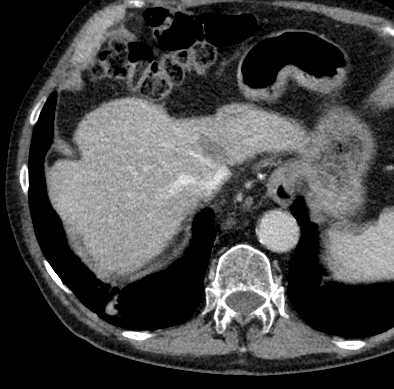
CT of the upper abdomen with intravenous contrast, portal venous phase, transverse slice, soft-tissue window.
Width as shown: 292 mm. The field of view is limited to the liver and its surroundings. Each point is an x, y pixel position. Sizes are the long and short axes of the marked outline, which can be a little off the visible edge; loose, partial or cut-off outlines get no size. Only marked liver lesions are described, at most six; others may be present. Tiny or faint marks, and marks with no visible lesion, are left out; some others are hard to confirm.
On this image: There is a hypoattenuating lesion mostly in the left hepatic lobe. It measures about 65 HU against about 105 HU in the liver around it. It shows heterogeneous contrast enhancement, from about 40 to 100 HU. Location on the image: (217, 146).
Impression: Hypoattenuating lesion mostly in the left hepatic lobe on this slice.